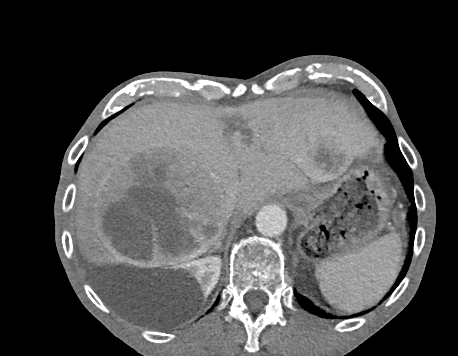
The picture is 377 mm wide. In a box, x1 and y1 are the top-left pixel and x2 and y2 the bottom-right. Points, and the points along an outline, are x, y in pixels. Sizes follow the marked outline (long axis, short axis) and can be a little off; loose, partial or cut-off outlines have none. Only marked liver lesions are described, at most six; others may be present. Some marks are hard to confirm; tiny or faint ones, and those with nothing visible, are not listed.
Abdominal CT, portal venous phase, axial image, soft-tissue window, W 360 L 60.
{"findings": "Three focal liver lesions are marked on this slice. (1) Hypoattenuating mass, 110 by 97 mm, mostly in the right hepatic lobe, outline 155,144 167,144 197,161 222,191 223,203 220,209 221,220 217,231 208,246 202,251 190,257 160,264 142,264 122,259 108,249 96,230 92,216 92,206 96,195 107,184 109,175 119,165 141,150. (2) Hypoattenuating mass in the left lobe, at (327, 155). (3) Hypoattenuating mass lesion, 34 by 24 mm, in the left lobe, outline 234,113 240,113 248,118 248,124 252,131 252,142 250,144 243,144 230,140 224,135 220,123 220,118 223,115.", "appearance": "Lesion 1 is hypoattenuating to the liver parenchyma by about 35 HU (55 versus 90 HU). It is partially enhancing, ranging from about 20 to 90 HU.", "impression": "Three liver lesions in both lobes, the largest 11.0 cm on this slice. All are hypoattenuating to the liver."}